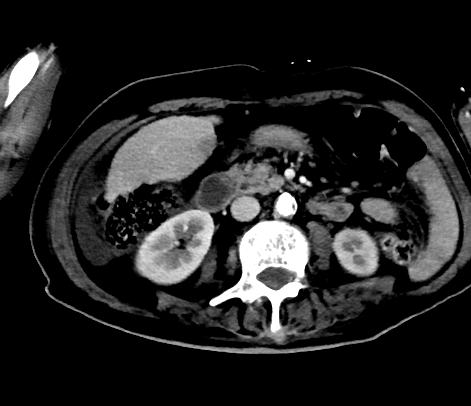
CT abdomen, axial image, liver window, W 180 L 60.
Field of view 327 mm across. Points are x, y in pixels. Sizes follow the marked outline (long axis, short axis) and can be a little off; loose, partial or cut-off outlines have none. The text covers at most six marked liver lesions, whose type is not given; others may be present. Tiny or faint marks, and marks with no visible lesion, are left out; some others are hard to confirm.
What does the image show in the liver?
A rounded hypoattenuating lesion is seen in the liver, abutting the liver capsule; it measures about 1.0 x 0.9 cm on this slice.
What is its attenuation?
It measures about 55 HU against about 80 HU in the liver around it.
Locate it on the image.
Position: (206, 146).